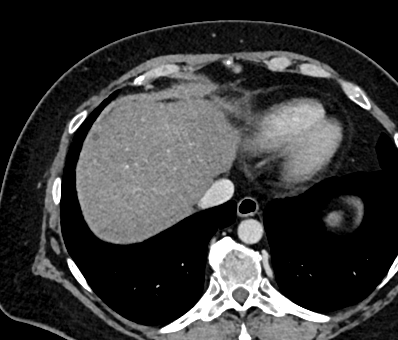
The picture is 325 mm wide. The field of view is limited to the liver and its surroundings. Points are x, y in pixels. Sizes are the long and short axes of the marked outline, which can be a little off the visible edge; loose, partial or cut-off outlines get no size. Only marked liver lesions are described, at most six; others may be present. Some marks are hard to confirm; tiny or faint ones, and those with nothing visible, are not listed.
CT abdomen, axial image, soft-tissue window, W 350 L 50.
Description: A hypoattenuating lesion is seen in the right hepatic lobe; it measures about 7 mm on this slice. At this size it is too small to characterize. Location on the image: (95, 137).
Impression: Hypoattenuating lesion in the right hepatic lobe, 7 mm on this slice.